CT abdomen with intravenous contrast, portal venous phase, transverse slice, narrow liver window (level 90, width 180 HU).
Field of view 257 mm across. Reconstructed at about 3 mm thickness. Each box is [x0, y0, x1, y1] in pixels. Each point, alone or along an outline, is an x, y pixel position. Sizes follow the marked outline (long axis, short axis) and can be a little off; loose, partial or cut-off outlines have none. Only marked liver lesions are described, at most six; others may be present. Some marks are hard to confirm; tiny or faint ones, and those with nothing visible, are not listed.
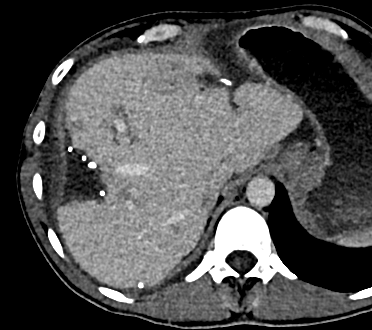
Hypoattenuating lesion in the liver, about 8 x 6 mm. It is too small to characterize. Its bounding box is [202, 197, 210, 207].